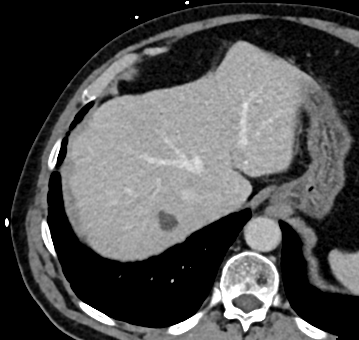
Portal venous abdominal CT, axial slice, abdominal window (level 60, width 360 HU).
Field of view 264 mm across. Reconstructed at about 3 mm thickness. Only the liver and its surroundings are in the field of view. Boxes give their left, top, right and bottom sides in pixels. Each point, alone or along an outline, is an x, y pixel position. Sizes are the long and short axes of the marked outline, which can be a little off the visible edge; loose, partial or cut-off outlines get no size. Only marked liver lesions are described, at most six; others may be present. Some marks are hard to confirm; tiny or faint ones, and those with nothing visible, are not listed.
A hypoattenuating focal lesion is seen in the right hepatic lobe; it measures about 17 x 13 mm on this slice. Its attenuation is about 15 HU; the adjacent liver is about 110 HU. Its margin is well defined. Its bounding box is left=157, top=211, right=177, bottom=230.